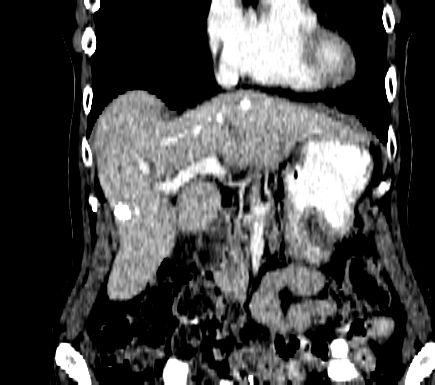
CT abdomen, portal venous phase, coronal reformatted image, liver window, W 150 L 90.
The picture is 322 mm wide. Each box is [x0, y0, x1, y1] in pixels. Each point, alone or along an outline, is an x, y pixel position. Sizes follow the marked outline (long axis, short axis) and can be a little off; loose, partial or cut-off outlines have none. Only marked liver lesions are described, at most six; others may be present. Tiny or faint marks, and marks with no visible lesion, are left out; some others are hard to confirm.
Findings: There is an oval markedly hyperattenuating lesion in the right hepatic lobe, measuring about 14 x 11 mm. A markedly hyperattenuating focus of over 300 HU lies within it at (123, 213). Outline: 117,202 125,202 125,205 128,206 128,218 117,218 117,215 115,214 115,206 117,205.
Impression: Oval markedly hyperattenuating lesion, 1.4 cm, in the right hepatic lobe.